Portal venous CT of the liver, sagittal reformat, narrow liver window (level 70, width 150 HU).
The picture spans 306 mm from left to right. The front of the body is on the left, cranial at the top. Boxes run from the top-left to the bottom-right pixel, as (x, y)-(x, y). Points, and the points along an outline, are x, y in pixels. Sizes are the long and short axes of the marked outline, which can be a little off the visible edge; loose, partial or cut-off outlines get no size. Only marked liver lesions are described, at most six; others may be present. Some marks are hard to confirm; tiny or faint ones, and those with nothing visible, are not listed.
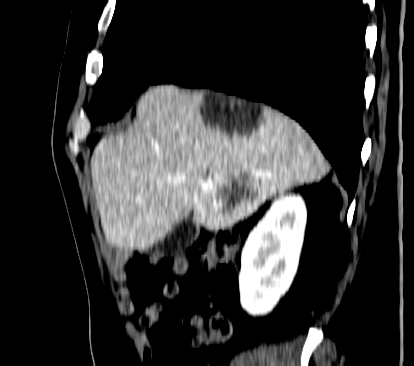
Findings: This plane shows two marked liver lesions. (1) Hypoattenuating mass lesion, 4.8 x 3.2 cm, in the right lobe, within (201, 91)-(263, 138). (2) Lobulated hypoattenuating, poorly enhancing mass lesion in the right lobe, at (238, 190). Only its margin lies in this plane. Lesion 1 is hypoattenuating to the liver parenchyma by about 70 HU (25 versus 95 HU). It is well circumscribed.
Impression: Two liver lesions in the right lobe, the largest 4.8 cm on this plane.